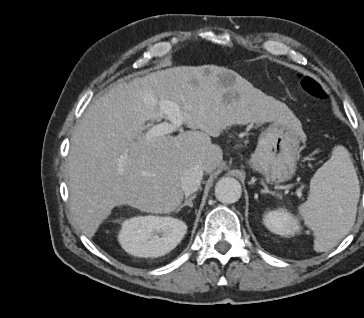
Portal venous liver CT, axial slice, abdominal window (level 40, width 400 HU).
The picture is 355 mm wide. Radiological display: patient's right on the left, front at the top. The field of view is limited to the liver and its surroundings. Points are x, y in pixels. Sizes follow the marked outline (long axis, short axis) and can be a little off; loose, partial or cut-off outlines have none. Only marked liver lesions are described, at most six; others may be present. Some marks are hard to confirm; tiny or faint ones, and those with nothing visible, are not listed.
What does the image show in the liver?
Three marked liver lesions are seen on this slice. (1) 3.3 x 1.9 cm poorly enhancing, hypoattenuating lesion in the left hepatic lobe, at (226, 80). (2) 1.0 x 0.8 cm rounded poorly enhancing, hypoattenuating lesion in the left hepatic lobe, at (194, 82). (3) Hypoattenuating focal lesion, 0.8 cm, in the left lobe, at (207, 71). At this size, lesion 3 is too small to characterize.
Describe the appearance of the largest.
Lesion 1 measures about 40 HU against about 80 HU in the liver around it.